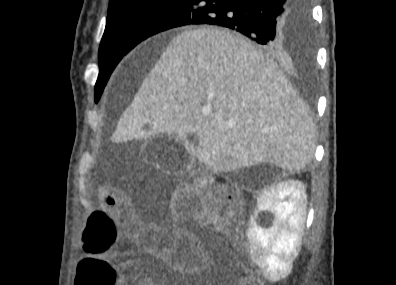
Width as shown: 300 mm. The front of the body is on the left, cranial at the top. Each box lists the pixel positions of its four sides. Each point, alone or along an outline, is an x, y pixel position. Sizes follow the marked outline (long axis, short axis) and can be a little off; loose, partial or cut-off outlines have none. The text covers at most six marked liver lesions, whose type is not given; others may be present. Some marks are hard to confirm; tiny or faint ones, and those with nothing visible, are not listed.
Portal venous CT of the liver, sagittal reformat, abdominal window (level 60, width 360 HU).
On this image: Two focal liver lesions are marked on this plane. (1) 1.4 x 1.0 cm ovoid hypoattenuating, poorly enhancing lesion in the right liver lobe, within left=186, top=132, right=199, bottom=147. (2) 0.8 cm hypoattenuating lesion in the liver, within left=142, top=124, right=151, bottom=131. Lesion 1 is hypoattenuating to the liver parenchyma by about 60 HU (45 versus 105 HU). Its margin is well defined.
IMPRESSION: Multiple liver lesions, up to 1.4 cm here.